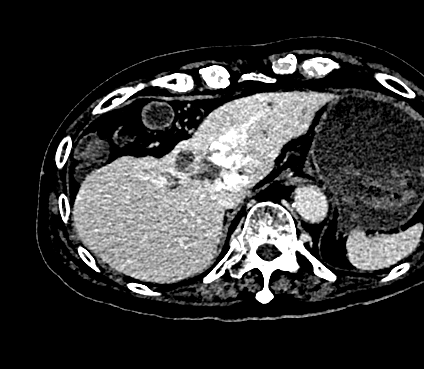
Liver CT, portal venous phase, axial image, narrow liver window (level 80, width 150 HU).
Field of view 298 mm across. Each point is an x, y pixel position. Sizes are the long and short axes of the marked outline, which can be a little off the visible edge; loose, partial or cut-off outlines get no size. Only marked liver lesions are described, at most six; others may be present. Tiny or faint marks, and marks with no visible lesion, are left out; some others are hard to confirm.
Description: There is a large heterogeneous mass in the liver. Position: (227, 164).
Impression: Large heterogeneous mass in the liver.